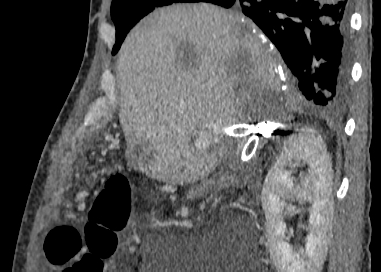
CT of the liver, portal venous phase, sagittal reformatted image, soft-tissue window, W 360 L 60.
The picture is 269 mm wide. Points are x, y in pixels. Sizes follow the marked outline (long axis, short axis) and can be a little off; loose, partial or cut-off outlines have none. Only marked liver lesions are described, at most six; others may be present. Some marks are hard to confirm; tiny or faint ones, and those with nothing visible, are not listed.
Description: There are four marked areas on this plane; they are parts of two liver lesions. (1a) Lobulated hypoattenuating, poorly enhancing part in the right liver lobe, 6.1 x 3.8 cm overall, at (257, 98). (2) Hypoattenuating, poorly enhancing lesion, 2.2 x 2.0 cm, in the liver, subcapsular, at (140, 153). (1b) 2.2 x 1.9 cm hypoattenuating, poorly enhancing part in the liver, at (187, 58). (1c) 1.4 x 1.3 cm rounded hypoattenuating part in the right lobe, posteriorly, at (243, 30). Part 1a's attenuation is about 40 HU; the adjacent liver is about 80 HU. Its outline is notched, as when neighboring lesions touch.
Conclusion: Multiple liver lesions, up to 6.1 cm here. All are hypoattenuating to the liver.